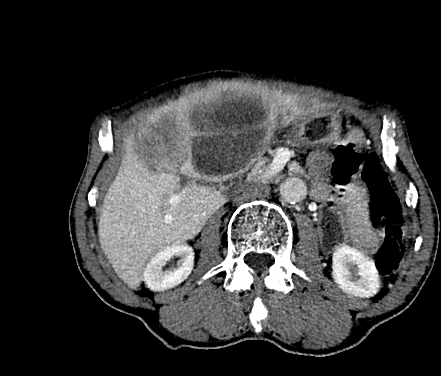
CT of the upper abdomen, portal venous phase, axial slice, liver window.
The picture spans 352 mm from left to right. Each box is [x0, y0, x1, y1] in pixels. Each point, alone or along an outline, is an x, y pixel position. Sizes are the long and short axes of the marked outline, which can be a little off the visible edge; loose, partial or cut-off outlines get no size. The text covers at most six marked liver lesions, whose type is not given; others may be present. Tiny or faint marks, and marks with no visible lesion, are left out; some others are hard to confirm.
On this image: There is a poorly enhancing, hypoattenuating mass lesion in the liver, measuring about 113 by 64 mm. It is hypoattenuating to the liver parenchyma by about 40 HU (45 versus 85 HU). Position: [132, 90, 267, 177].
Impression: Poorly enhancing, hypoattenuating mass lesion in the liver, 11.3 cm on this slice.